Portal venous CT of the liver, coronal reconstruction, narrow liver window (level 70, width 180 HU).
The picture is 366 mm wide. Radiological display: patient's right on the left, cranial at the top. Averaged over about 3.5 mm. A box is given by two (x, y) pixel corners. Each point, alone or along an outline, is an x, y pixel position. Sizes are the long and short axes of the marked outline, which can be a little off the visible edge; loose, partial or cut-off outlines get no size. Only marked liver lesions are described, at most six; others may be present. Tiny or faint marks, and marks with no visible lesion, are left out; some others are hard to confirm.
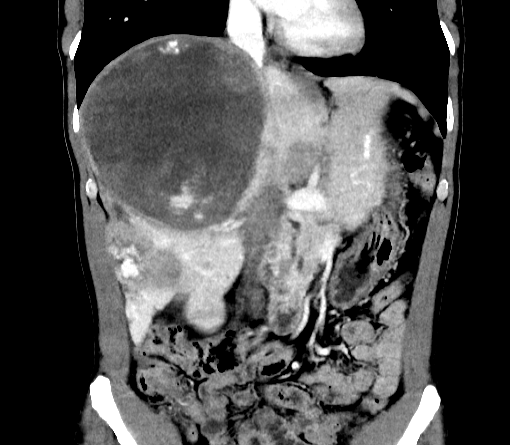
Description: This plane shows three marked liver lesions. (1) Large poorly enhancing, hypoattenuating mass, mostly in the right hepatic lobe, subcapsular, at (176, 128). (2) Mass, 58 x 42 mm, in the right liver lobe, within (110, 230)-(181, 297). (3) 30 x 22 mm oval slightly hypoattenuating mass in the liver, within (281, 143)-(313, 180). Lesion 1's attenuation is about 40 HU; the adjacent liver is about 105 HU.
Impression: Multiple liver lesions.